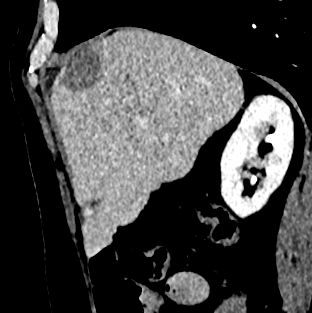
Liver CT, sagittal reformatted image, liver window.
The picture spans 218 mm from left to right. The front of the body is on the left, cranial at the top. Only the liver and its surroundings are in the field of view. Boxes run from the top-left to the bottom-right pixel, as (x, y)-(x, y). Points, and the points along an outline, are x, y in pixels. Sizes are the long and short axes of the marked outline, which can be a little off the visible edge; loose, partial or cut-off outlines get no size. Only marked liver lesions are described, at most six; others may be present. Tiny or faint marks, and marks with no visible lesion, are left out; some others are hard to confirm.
Findings: This plane shows a hypoattenuating mass in the liver, about 3.4 x 2.5 cm. It measures about 65 HU against about 100 HU in the liver around it. Its outline runs through (81, 46) (89, 46) (97, 51) (100, 56) (100, 66) (96, 79) (92, 85) (88, 88) (82, 89) (81, 91) (72, 91) (65, 85) (62, 79) (64, 64) (68, 54).
Impression: Hypoattenuating mass in the liver, up to 3.4 cm here.